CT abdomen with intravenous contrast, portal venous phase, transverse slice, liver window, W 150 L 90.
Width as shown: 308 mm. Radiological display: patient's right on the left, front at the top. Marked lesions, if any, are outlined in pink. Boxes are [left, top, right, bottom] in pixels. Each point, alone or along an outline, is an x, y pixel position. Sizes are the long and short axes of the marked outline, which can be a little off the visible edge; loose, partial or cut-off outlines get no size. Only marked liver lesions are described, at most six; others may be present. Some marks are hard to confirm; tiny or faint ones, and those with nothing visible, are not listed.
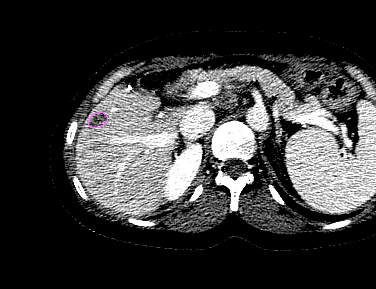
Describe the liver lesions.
There is an oval hypoattenuating lesion in the right liver lobe, measuring about 1.6 x 1.1 cm.
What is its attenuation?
It is hypoattenuating to the liver parenchyma by about 50 HU (65 versus 115 HU).